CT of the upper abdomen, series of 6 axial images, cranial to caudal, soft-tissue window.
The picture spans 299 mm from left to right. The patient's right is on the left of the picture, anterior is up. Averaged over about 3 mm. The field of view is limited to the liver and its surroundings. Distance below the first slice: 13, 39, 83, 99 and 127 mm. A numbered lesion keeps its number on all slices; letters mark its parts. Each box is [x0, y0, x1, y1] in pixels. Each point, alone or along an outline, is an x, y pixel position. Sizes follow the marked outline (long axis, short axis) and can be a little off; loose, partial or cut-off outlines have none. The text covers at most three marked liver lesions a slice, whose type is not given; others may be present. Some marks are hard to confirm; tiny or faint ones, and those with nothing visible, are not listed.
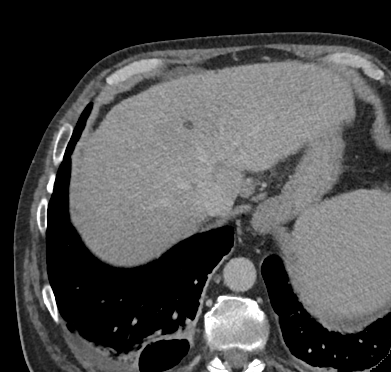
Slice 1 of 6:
(1) A hypoattenuating lesion is seen in the left hepatic lobe; it measures about 8 mm on this slice. It is too small to characterize. Its bounding box is [184, 120, 192, 129].
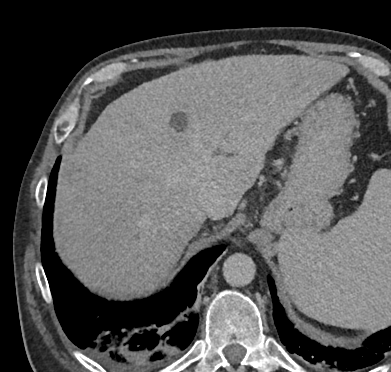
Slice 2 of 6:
This slice shows two marked liver lesions. (2) Slightly hypoattenuating focal lesion, in the right lobe, at (73, 171). It is larger on the slices below. (3) Round hypoattenuating lesion, 16 by 15 mm, in the left lobe, within [169, 112, 188, 131]. Lesion 2 is hypoattenuating to the liver parenchyma by about 15 HU (45 versus 60 HU).
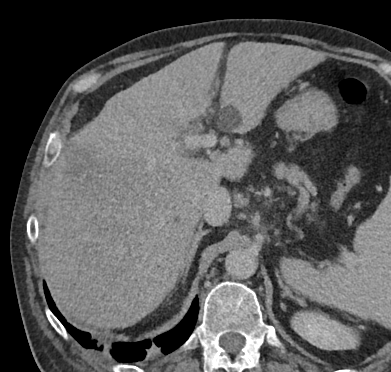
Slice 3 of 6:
Three focal liver lesions are marked on this slice. (2) Large faintly hypoattenuating lesion mostly in the right hepatic lobe, at (108, 181). (4) Round hypoattenuating lesion, 20 by 18 mm, in the left lobe, within [218, 105, 241, 130]. (5) Hypoattenuating lesion, 4 mm, in the liver, within [174, 217, 179, 221]. At this size, lesion 5 is too small to characterize. Lesion 2 is hypoattenuating to the liver parenchyma by about 15 HU (45 versus 60 HU).
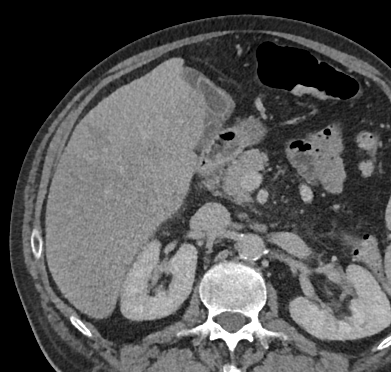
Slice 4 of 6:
This slice shows two marked liver lesions. (6) Mildly hypoattenuating lesion, 23 by 18 mm, in the right liver lobe, within [86, 124, 109, 150]. (7) Faintly hypoattenuating focal lesion, in the liver, at (151, 150). Lesion 6 measures about 50 HU against about 65 HU in the liver around it.
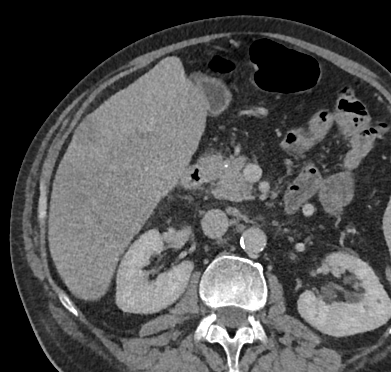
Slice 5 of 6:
(6) This slice shows a round hypoattenuating lesion in the right liver lobe, subcapsular, about 21 by 19 mm. Its attenuation is about 45 HU; the adjacent liver is about 65 HU. Its bounding box is [76, 118, 100, 143].
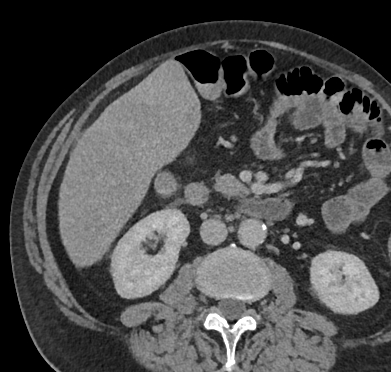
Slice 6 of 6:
(8) There is a faintly hypoattenuating mass in the liver. It is hypoattenuating to the liver parenchyma by about 10 HU (55 versus 65 HU). Location on the image: (143, 115).
Impression: More than 15 liver lesions are marked in the scan in both lobes.